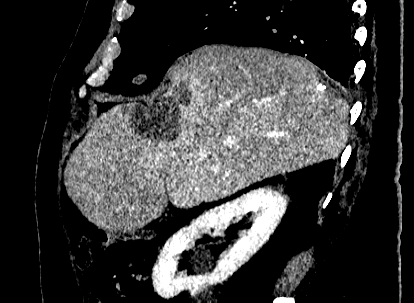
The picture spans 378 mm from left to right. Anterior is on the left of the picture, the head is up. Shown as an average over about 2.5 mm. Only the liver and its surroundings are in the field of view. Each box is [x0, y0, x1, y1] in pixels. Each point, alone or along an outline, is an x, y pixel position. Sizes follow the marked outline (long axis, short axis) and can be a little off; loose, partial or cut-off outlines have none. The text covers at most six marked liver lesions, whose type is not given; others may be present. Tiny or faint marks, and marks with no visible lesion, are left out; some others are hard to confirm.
CT of the upper abdomen, sagittal reformatted image, narrow liver window (level 60, width 160 HU).
A hypoattenuating mass lesion is seen mainly in the right lobe; it measures about 68 x 48 mm on this plane. It measures about 25 HU against about 75 HU in the liver around it. Its bounding box is [130, 80, 191, 140].